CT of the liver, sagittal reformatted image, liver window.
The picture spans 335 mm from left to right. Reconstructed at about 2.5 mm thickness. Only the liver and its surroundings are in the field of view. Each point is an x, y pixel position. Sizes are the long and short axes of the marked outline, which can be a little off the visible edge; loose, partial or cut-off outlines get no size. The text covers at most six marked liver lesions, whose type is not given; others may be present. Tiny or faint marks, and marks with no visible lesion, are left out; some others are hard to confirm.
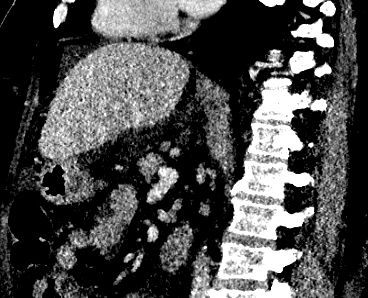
{"findings": "No focal liver lesion is marked on this plane."}